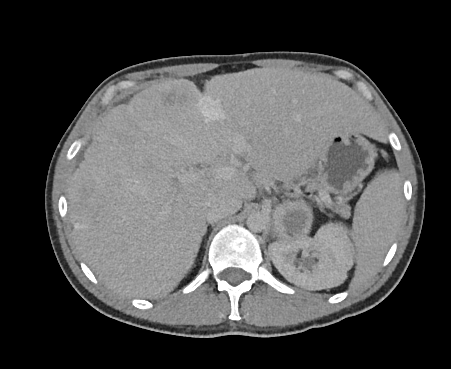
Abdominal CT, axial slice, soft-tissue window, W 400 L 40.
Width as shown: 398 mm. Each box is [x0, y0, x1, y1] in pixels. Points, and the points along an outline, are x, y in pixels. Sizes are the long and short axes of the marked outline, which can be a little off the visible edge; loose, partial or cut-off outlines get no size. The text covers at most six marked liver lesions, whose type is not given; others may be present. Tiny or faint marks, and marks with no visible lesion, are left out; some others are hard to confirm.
This slice shows at least two marked liver lesions. (1) Hypoattenuating mass, in the liver, at (186, 97). It is larger on the slices below. (2) Hyperattenuating focal lesion in the left hepatic lobe, at (211, 106). Lesion 1 measures about 65 HU against about 85 HU in the liver around it.